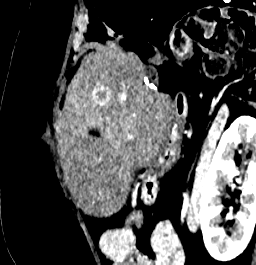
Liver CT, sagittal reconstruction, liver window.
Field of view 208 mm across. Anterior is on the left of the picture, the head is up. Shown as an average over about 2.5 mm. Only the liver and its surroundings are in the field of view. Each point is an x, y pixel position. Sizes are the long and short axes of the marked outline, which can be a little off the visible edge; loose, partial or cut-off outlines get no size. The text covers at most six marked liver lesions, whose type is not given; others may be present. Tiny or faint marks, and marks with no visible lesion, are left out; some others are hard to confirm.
Description: There is an almost isoattenuating lesion in the liver. It measures about 75 HU against about 70 HU in the liver around it. It lies at (101, 94).
Conclusion: Almost isoattenuating lesion in the liver.